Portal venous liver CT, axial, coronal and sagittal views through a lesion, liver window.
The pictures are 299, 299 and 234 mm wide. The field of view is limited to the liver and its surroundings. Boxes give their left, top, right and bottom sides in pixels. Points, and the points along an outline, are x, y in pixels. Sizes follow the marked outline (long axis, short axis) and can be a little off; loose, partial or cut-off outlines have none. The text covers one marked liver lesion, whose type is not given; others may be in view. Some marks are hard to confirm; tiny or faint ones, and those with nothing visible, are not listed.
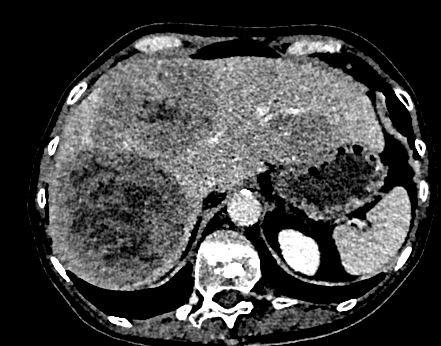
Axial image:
There is a hypoattenuating lesion in the left hepatic lobe, measuring about 4.6 x 3.4 cm. It is hypoattenuating to the liver parenchyma by about 20 HU (70 versus 90 HU). It lies within left=270, top=113, right=332, bottom=162.
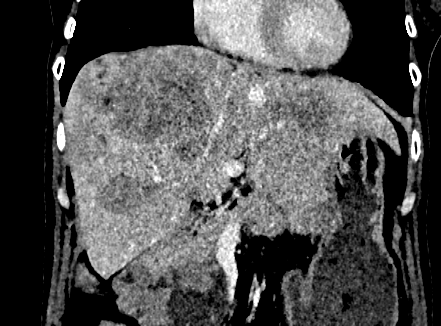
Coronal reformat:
It lies at (311, 110).
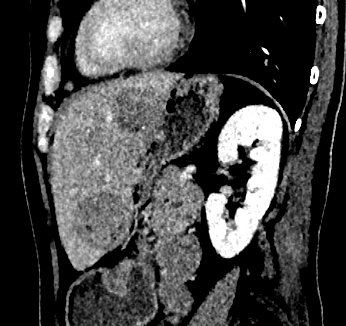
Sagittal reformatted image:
3.5 x 3.1 cm. It lies within left=112, top=87, right=162, bottom=135.
Summary: Hypoattenuating lesion in the left hepatic lobe.